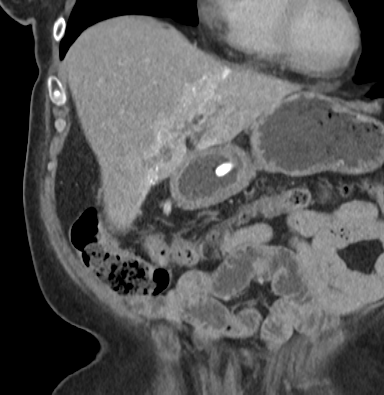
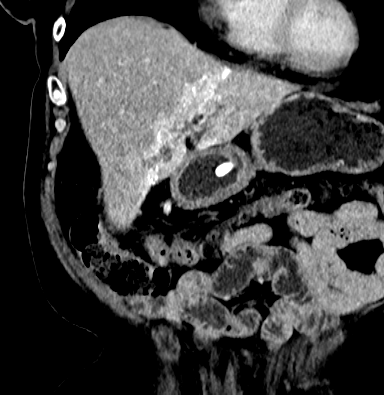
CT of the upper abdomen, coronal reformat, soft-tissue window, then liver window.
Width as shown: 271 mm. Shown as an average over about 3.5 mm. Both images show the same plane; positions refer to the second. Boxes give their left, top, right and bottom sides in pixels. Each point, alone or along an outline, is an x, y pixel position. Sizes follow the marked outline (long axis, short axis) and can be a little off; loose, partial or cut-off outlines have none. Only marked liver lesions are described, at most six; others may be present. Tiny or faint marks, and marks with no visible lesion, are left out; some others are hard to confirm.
- Findings: A hypoattenuating focal lesion is seen in the liver.
- Appearance: It measures about 60 HU against about 100 HU in the liver around it.
- Position: (164, 157).
- Impression: Hypoattenuating focal lesion in the liver on this plane.